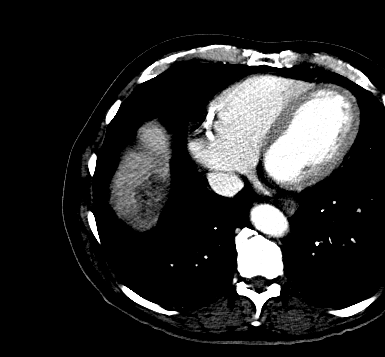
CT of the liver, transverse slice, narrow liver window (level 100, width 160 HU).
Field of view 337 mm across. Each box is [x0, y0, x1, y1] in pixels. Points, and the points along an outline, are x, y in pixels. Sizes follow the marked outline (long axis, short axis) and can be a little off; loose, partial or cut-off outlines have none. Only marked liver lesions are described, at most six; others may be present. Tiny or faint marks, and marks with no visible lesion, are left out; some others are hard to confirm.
Description: There is a hypoattenuating lesion in the right hepatic lobe, abutting the liver capsule. It measures about 60 HU against about 95 HU in the liver around it. Position: (151, 197).
Conclusion: Hypoattenuating lesion in the right hepatic lobe.